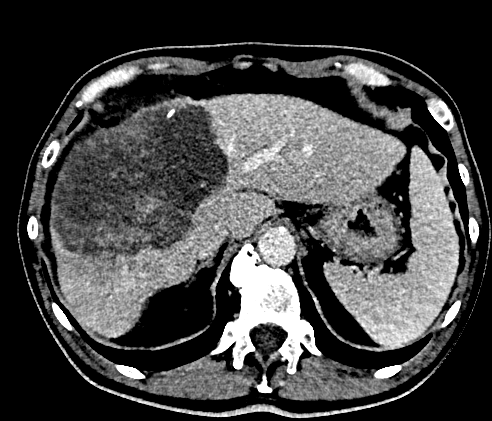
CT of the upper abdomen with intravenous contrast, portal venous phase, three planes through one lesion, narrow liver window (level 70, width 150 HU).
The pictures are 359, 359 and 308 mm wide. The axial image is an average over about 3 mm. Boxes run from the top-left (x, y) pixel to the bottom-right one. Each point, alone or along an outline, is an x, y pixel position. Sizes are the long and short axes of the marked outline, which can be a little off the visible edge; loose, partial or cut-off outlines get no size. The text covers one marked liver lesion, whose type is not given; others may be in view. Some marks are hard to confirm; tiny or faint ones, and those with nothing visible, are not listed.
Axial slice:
Oval poorly enhancing, hypoattenuating lesion mainly in the right lobe, about 144 x 101 mm. It is hypoattenuating to the liver parenchyma by about 50 HU (35 versus 85 HU). It lies within (53, 104) to (227, 257).
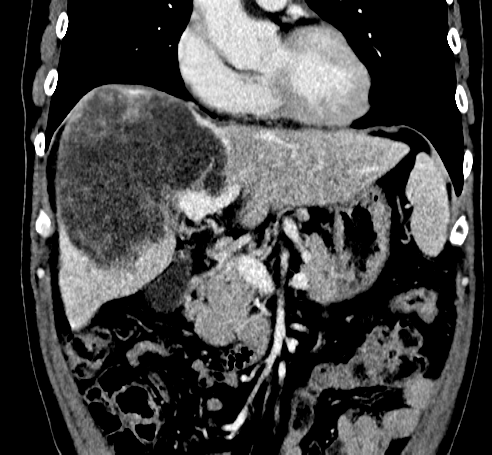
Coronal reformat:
138 x 120 mm. It lies within (58, 86) to (225, 270).
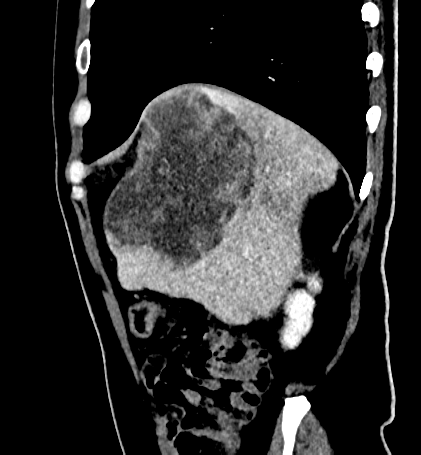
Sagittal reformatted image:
136 x 92 mm. Its bounding box is (111, 86) to (255, 270).
Summary: The lesion has a longest axial diameter of 148 mm over all slices, spans 136 mm from top to bottom and holds about 820 mL.